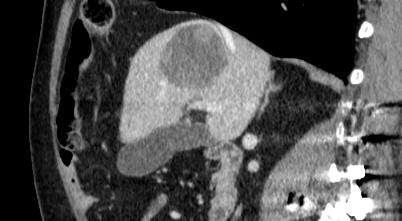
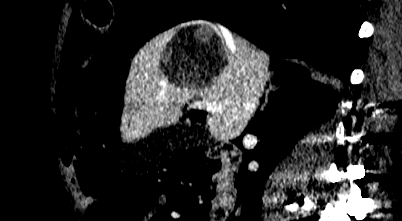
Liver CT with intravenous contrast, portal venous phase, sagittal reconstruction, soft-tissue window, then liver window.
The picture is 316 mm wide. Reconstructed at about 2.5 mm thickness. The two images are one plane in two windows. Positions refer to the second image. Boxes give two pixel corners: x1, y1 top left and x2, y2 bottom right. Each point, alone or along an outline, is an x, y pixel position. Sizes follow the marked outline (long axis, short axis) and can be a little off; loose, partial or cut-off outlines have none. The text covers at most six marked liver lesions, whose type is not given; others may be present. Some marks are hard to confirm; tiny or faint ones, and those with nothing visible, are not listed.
A hypoattenuating mass lesion is seen in the liver; it measures about 56 x 53 mm on this plane. It measures about 50 HU against about 130 HU in the liver around it. It is partially enhancing, ranging from about 25 to 85 HU. It is well defined. Its outline runs through 190,24 208,25 222,39 224,49 226,52 227,63 220,71 220,73 215,77 213,84 207,92 199,92 198,90 187,87 178,87 177,85 170,83 160,68 162,53 167,44 174,36 176,30 184,27 185,25.